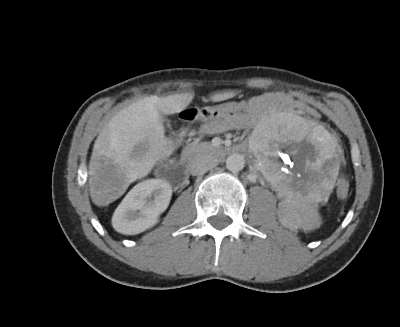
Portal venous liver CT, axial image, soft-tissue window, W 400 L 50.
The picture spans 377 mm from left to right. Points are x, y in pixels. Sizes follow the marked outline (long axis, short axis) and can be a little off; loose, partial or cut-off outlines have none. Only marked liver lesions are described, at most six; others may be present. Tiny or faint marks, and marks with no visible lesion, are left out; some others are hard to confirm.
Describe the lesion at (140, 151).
Ovoid hypoattenuating lesion in the right hepatic lobe. This slice passes near its upper end. It is hypoattenuating to the liver parenchyma by about 40 HU (65 versus 105 HU).
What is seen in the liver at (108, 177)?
Poorly enhancing, hypoattenuating mass in the right lobe. It is hypoattenuating to the liver parenchyma by about 35 HU (60 versus 95 HU).